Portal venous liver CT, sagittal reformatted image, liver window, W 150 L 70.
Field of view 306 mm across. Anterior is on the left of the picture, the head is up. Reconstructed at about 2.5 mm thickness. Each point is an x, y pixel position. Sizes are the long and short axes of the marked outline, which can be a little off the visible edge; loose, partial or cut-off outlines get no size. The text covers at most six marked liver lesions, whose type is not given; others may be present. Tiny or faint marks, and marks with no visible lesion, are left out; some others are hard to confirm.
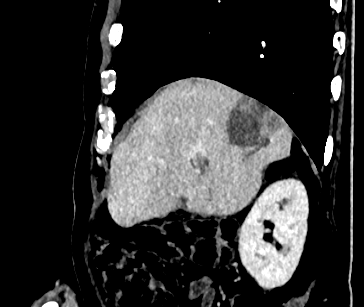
There is a round poorly enhancing, hypoattenuating mass lesion in the right hepatic lobe, posteriorly, abutting the liver capsule, measuring about 46 x 45 mm. It is hypoattenuating to the liver parenchyma by about 45 HU (50 versus 95 HU).